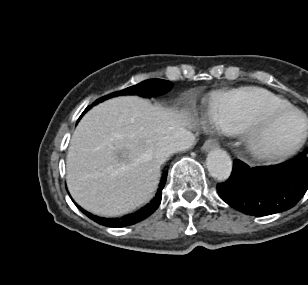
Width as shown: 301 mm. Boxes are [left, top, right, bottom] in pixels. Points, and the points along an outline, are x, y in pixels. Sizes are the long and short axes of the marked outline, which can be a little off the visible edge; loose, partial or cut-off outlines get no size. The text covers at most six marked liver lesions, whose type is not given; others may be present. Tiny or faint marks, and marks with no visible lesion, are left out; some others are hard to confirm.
CT of the upper abdomen with intravenous contrast, portal venous phase, transverse slice, soft-tissue window, W 400 L 50.
Findings: There is a hypoattenuating lesion in the right lobe, measuring about 19 by 17 mm. Its attenuation is about 80 HU; the adjacent liver is about 110 HU. Position: [114, 148, 131, 164].
Conclusion: Hypoattenuating lesion in the right lobe, up to 1.9 cm here.